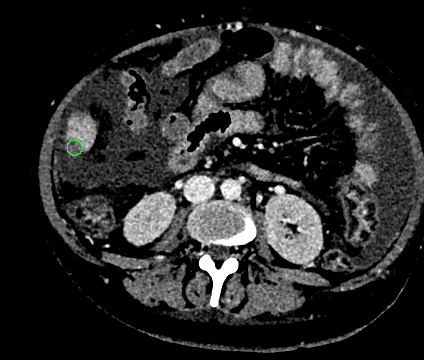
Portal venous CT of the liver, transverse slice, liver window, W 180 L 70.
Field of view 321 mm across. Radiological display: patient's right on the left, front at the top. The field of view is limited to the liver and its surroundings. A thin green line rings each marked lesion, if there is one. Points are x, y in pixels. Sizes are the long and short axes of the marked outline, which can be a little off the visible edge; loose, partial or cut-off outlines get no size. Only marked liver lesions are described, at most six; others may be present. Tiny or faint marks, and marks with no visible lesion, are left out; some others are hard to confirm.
Description: There is a round focal lesion in the right hepatic lobe, measuring about 11 by 11 mm.
Impression: Round focal lesion in the right hepatic lobe, up to 1.1 cm here.